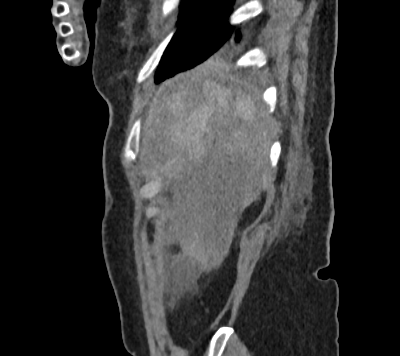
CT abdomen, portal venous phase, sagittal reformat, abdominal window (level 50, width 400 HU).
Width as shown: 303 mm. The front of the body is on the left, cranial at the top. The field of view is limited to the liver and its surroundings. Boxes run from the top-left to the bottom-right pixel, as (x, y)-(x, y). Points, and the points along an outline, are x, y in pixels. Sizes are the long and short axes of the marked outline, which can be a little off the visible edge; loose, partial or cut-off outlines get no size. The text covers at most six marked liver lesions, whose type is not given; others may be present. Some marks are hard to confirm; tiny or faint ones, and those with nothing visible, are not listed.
One marked liver lesion appears as four separate parts on this plane. (1a) Large lobulated poorly enhancing, hypoattenuating part in the right hepatic lobe, at (212, 188). (1b) Hypoattenuating part in the right liver lobe, at (157, 145). (1c) Hypoattenuating part in the right liver lobe, at (192, 85). (1d) Hypoattenuating part in the right lobe, at (235, 91). Part 1a measures about 35 HU against about 65 HU in the liver around it. Its outline is notched, as when neighboring lesions touch.